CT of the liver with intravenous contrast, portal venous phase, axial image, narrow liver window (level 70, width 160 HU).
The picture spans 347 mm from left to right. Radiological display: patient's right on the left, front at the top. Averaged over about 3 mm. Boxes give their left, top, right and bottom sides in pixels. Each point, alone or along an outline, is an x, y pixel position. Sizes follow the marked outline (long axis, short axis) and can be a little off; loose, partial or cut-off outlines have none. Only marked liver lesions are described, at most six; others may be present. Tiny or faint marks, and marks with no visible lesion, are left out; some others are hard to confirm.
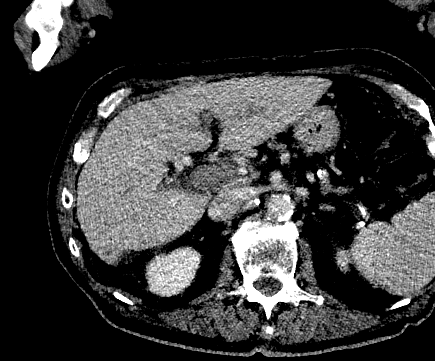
{"findings": "This slice shows a hypoattenuating mass lesion in the liver.", "appearance": "It is hypoattenuating to the liver parenchyma by about 25 HU (50 versus 75 HU). Its outline is notched, as when neighboring lesions touch.", "position": "(210, 175).", "impression": "Hypoattenuating mass lesion in the liver on this slice."}